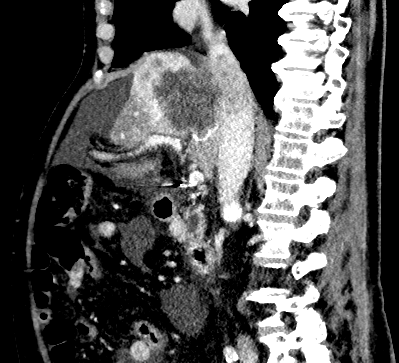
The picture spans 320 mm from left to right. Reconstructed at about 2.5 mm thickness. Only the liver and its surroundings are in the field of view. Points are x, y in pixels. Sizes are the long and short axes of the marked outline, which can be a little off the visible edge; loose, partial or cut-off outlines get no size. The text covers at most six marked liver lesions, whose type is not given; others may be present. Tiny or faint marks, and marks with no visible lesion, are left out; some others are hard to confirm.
CT of the upper abdomen, sagittal reconstruction, liver window.
Findings: This plane shows a large lobulated hypoattenuating mass lesion mostly in the left hepatic lobe. It measures about 40 HU against about 85 HU in the liver around it. Its attenuation is heterogeneous, from about 10 to 110 HU. Its outline is notched, as when neighboring lesions touch. Position: (188, 97).
Summary: Large lobulated hypoattenuating mass lesion mostly in the left hepatic lobe on this plane.